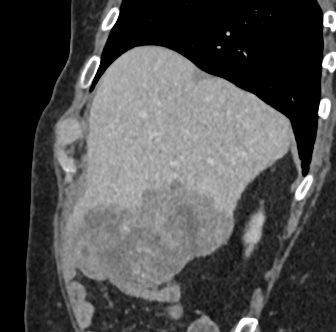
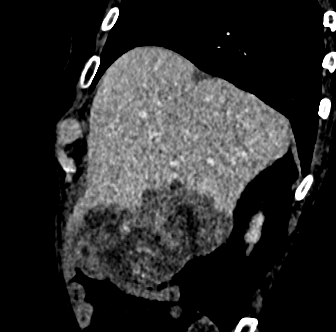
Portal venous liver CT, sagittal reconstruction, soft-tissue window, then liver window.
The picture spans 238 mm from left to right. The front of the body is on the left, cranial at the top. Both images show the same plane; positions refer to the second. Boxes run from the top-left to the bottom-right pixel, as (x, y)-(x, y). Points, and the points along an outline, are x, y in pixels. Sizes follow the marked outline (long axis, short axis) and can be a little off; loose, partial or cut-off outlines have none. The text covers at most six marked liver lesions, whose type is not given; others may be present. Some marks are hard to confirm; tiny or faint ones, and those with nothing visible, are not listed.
Hypoattenuating lesion in the right hepatic lobe, subcapsular, about 117 by 67 mm. It measures about 60 HU against about 105 HU in the liver around it. It is partially enhancing, ranging from about 30 to 85 HU. Its outline runs through (174, 180) (212, 198) (213, 207) (228, 216) (230, 225) (223, 241) (210, 251) (190, 256) (177, 271) (159, 282) (123, 286) (107, 276) (86, 271) (79, 250) (67, 238) (66, 229) (70, 223) (79, 221) (87, 209) (110, 204) (135, 212) (147, 188).